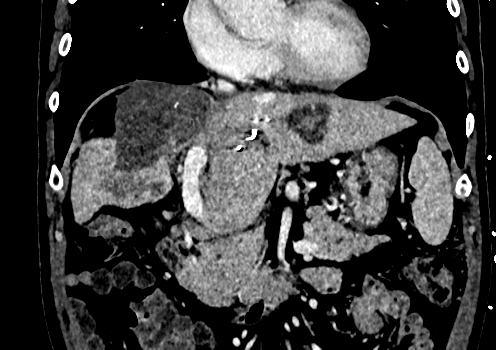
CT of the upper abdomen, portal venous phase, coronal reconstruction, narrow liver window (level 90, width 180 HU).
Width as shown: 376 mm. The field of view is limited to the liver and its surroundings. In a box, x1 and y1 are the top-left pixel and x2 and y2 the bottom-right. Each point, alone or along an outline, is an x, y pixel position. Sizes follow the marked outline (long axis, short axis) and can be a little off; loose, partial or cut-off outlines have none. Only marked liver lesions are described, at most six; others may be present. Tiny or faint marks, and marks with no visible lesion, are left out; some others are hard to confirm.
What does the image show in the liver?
This plane shows three marked areas, which belong to two liver lesions. (1a) Large lobulated poorly enhancing, hypoattenuating part, mainly in the right lobe, subcapsular, at (161, 116). (2) 35 by 34 mm round hypoattenuating lesion in the left hepatic lobe, outline 302,102 322,102 327,104 329,112 326,123 326,132 324,138 319,143 311,144 306,142 288,127 286,122 286,117 288,113 296,104. (1b) Hypoattenuating, poorly enhancing part, 12 by 9 mm, in the right hepatic lobe, outline 151,183 159,183 161,185 162,192 158,194 151,192 148,188.
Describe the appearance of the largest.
Part 1a is hypoattenuating to the liver parenchyma by about 50 HU (50 versus 100 HU). It could be a cluster of lesions or two adjacent lesions that have merged.